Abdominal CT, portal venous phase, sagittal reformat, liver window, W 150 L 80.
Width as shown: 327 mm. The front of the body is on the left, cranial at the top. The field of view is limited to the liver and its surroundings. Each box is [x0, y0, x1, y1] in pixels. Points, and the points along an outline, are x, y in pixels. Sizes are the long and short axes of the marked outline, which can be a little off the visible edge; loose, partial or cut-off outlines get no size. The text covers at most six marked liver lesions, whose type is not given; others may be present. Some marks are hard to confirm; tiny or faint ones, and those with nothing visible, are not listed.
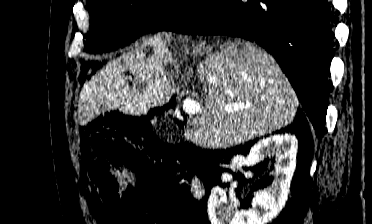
On this image: There are four marked areas on this plane; they are parts of two liver lesions. (1a) Hypoattenuating, poorly enhancing part, 5.6 x 3.5 cm, in the right liver lobe, outline 174,35 177,37 194,37 196,39 195,49 201,56 197,66 197,74 201,92 180,90 179,88 173,86 170,82 170,79 163,67 162,60 165,54 169,53 167,43. (2) Hypoattenuating lesion, in the right hepatic lobe, at (211, 44). (1b) Hypoattenuating part, in the liver, at (139, 84). (1c) 1.0 x 1.0 cm hypoattenuating part in the liver, outline 146,46 152,46 153,48 152,55 146,55 144,51 144,48. Part 1a measures about 45 HU against about 90 HU in the liver around it.
Impression: Multiple liver lesions, up to 5.6 cm here. All are hypoattenuating to the liver.